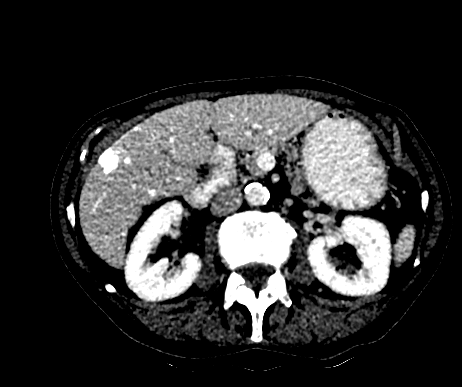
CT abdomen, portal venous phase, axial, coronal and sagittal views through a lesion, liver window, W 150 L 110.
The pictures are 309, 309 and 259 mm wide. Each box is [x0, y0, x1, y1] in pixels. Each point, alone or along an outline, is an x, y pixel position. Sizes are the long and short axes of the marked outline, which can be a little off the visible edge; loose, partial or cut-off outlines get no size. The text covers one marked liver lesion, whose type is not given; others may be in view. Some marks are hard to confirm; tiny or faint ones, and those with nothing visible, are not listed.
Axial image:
Markedly hyperattenuating lesion in the right hepatic lobe, about 1.4 x 1.3 cm. Its bounding box is [99, 150, 117, 170].
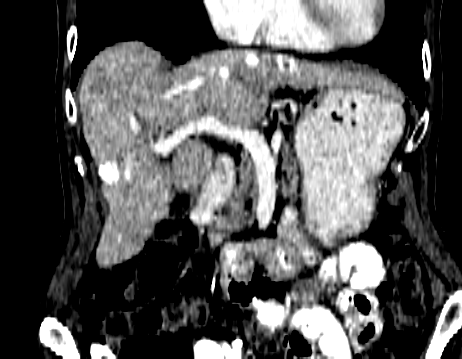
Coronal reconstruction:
1.6 x 1.3 cm. Position: [99, 162, 117, 183].
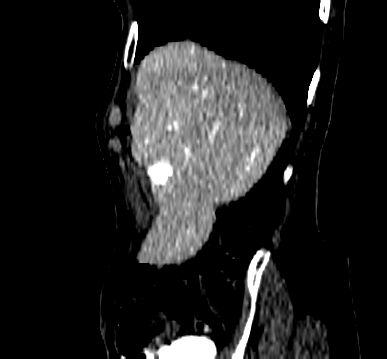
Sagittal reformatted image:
1.6 x 1.4 cm. Position: [150, 162, 170, 183].
Conclusion: The lesion is 1.3 x 1.4 x 1.5 cm in extent (transverse x anteroposterior x craniocaudal), about 1.3 mL.